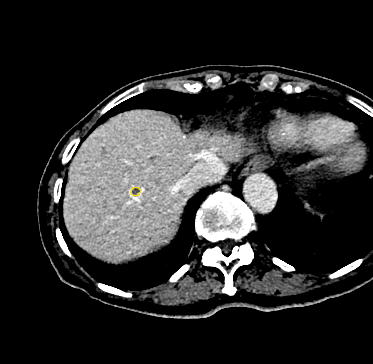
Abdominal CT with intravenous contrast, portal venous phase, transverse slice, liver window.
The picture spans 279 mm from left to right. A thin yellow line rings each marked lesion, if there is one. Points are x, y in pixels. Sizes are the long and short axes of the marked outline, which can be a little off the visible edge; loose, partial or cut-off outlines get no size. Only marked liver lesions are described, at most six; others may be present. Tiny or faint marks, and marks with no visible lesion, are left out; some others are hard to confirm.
Description: Hypoattenuating focal lesion in the right liver lobe, about 6 mm. At this size it is too small to characterize.
IMPRESSION: Hypoattenuating focal lesion in the right liver lobe, up to 6 mm here.